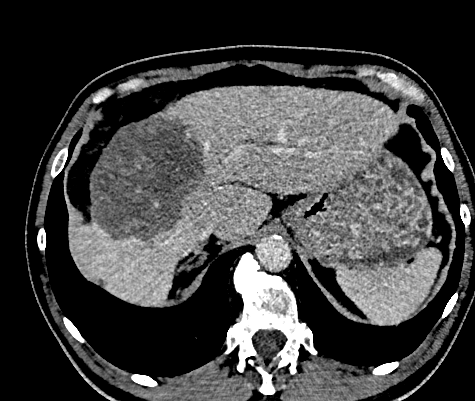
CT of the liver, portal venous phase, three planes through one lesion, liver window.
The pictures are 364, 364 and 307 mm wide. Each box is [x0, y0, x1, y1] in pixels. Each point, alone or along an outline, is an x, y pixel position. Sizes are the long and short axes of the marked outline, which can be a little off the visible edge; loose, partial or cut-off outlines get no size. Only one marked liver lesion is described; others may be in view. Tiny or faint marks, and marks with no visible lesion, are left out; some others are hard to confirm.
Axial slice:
Ovoid hypoattenuating, poorly enhancing lesion mostly in the right hepatic lobe, abutting the liver capsule, about 10.4 x 7.5 cm. It is hypoattenuating to the liver parenchyma by about 50 HU (40 versus 90 HU). It lies within [91, 117, 203, 240].
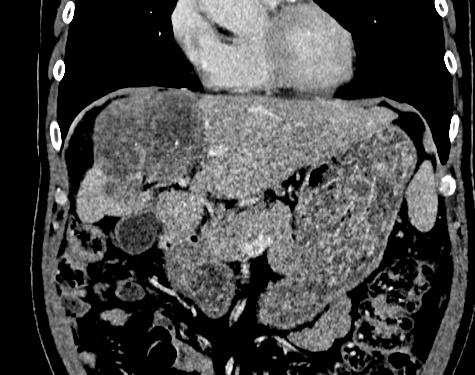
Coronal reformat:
10.1 x 7.2 cm. Location on the image: [95, 91, 203, 199].
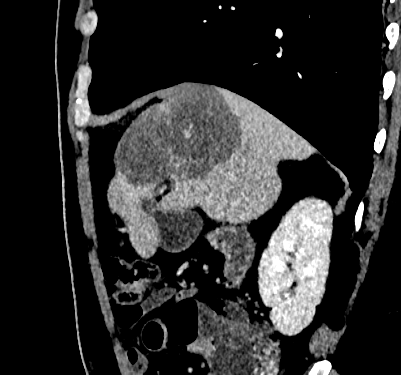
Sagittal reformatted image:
9.9 x 6.9 cm. It lies within [116, 85, 240, 184].
Impression: The lesion has a longest axial diameter of 106 mm over all slices, spans 94 mm from top to bottom and holds about 320 mL.